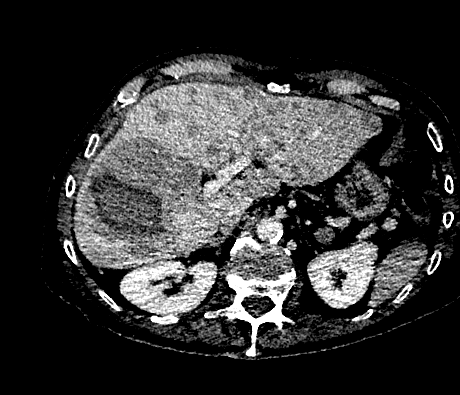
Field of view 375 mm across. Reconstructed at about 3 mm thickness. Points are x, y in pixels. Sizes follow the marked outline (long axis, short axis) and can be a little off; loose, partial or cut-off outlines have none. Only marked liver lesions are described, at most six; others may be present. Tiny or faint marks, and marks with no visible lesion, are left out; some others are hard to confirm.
Abdominal CT with intravenous contrast, portal venous phase, transverse slice, liver window, W 160 L 90.
At least five marked liver lesions are seen on this slice. (1) 99 by 88 mm hypoattenuating mass mainly in the right lobe, at (133, 194). (2) Hypoattenuating lesion, in the liver, at (161, 116). (3) 10 by 8 mm round hypoattenuating lesion in the liver, at (212, 150). (4) Hypoattenuating lesion in the left lobe, at (375, 127). (5) 6 mm hypoattenuating lesion in the left lobe, at (295, 105). Lesion 1 measures about 75 HU against about 110 HU in the liver around it. It shows heterogeneous contrast enhancement, from about 40 to 105 HU.